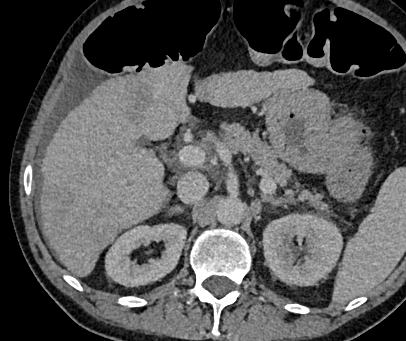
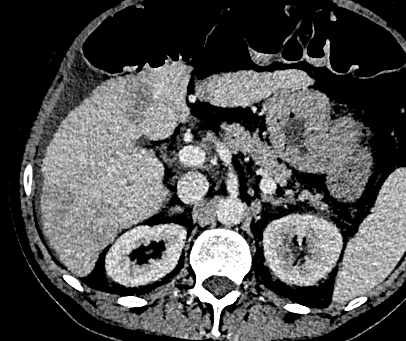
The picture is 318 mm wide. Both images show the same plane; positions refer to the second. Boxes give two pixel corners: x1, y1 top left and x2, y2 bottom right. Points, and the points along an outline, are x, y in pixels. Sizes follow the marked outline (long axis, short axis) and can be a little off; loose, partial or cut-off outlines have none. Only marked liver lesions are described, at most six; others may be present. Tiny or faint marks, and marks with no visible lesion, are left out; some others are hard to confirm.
CT of the upper abdomen, portal venous phase, axial slice, soft-tissue window, then liver window.
- Findings: At least two marked liver lesions are seen on this slice. (1) Faintly hypoattenuating mass in the liver, at (135, 95). This slice passes near its lower end. (2) Hypoattenuating lesion, in the left hepatic lobe, at (204, 87). It is larger on the slices above.
- Appearance: Lesion 1 is hypoattenuating to the liver parenchyma by about 15 HU (60 versus 75 HU).
- Impression: Multiple liver lesions.